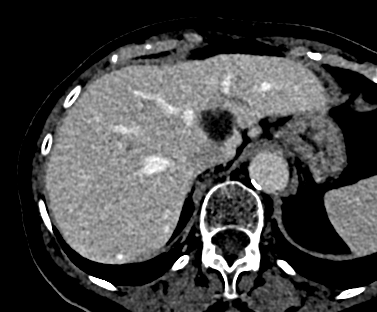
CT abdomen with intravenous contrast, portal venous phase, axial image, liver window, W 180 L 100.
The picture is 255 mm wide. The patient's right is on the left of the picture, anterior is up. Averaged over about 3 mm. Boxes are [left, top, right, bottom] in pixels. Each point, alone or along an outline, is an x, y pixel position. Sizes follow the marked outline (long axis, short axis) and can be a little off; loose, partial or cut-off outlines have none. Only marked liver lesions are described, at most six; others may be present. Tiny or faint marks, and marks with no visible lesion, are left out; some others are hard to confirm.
FINDINGS: This slice shows a round hypoattenuating lesion in the liver, about 2.4 x 2.2 cm. It is hypoattenuating to the liver parenchyma by about 90 HU (20 versus 110 HU). Its outline runs through 216,109 228,111 233,117 231,133 219,141 212,139 208,135 200,121 201,114 203,112.
Conclusion: Round hypoattenuating lesion in the liver, up to 2.4 cm here.